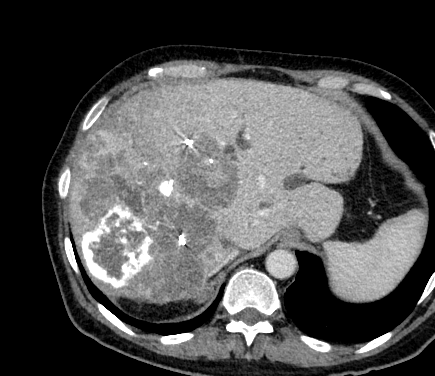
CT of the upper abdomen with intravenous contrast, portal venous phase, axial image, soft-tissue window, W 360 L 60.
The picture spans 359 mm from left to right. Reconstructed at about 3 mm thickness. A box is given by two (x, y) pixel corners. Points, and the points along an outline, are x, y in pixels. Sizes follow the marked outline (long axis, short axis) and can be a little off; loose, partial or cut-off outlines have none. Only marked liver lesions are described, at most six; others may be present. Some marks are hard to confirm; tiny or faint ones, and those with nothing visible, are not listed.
FINDINGS: There is a large lobulated heterogeneous mass lesion mostly in the right hepatic lobe, subcapsular. It may consist of adjoining lesions. A markedly hyperattenuating focus of over 500 HU lies within it at (94, 268). It lies at (141, 235).
Summary: Large lobulated heterogeneous mass lesion mostly in the right hepatic lobe on this slice.